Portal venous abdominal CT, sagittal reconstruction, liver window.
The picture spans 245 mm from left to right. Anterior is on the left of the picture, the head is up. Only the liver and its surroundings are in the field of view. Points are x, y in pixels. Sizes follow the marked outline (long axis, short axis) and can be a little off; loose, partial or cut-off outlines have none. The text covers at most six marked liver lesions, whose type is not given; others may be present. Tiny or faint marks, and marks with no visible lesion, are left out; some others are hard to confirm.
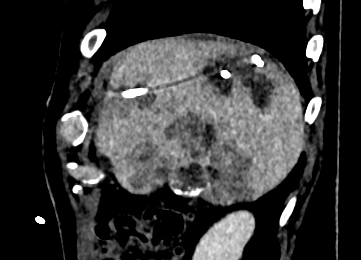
Three marked liver lesions are seen on this plane. (1) Large hypoattenuating lesion in the right lobe, subcapsular, at (194, 158). (2) Lobulated hypoattenuating mass, 5.0 x 3.6 cm overall, in the right liver lobe, posteriorly, at (237, 68). (3) Hypoattenuating lesion, in the right lobe, anteriorly, at (122, 111). This plane passes near its edge. Lesion 1 is hypoattenuating to the liver parenchyma by about 30 HU (80 versus 110 HU). It is heterogeneous, ranging from about 35 to 110 HU. Its outline is notched, as when neighboring lesions touch. A markedly hyperattenuating focus of over 1000 HU lies within it.